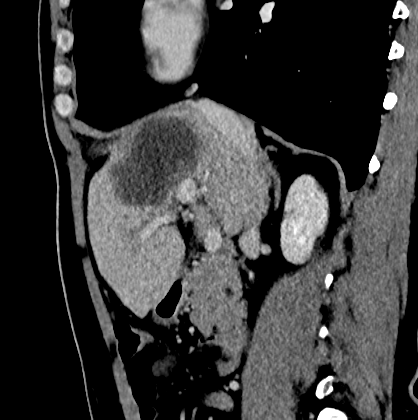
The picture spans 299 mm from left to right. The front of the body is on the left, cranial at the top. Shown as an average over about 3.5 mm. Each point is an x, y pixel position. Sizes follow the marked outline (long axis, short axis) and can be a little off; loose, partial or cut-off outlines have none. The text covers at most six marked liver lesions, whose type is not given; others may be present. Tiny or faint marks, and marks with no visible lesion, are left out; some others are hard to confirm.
Portal venous abdominal CT, sagittal reconstruction, liver window, W 200 L 80.
There is a poorly enhancing, hypoattenuating lesion in the liver, measuring about 78 by 50 mm. Its attenuation is about 35 HU; the adjacent liver is about 90 HU.